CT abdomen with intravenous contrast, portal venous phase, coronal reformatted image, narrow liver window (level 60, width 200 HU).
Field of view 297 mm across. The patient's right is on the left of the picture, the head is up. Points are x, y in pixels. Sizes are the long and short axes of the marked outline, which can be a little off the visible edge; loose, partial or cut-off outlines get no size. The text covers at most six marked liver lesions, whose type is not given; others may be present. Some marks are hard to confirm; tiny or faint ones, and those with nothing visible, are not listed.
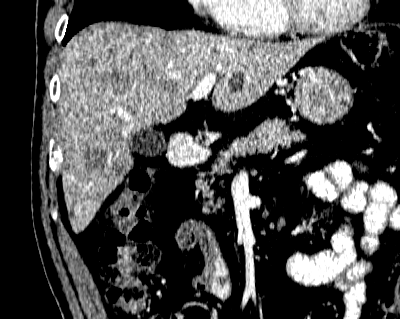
FINDINGS: Six marked liver lesions are seen on this plane. (1) 23 by 18 mm oval hypoattenuating focal lesion in the right liver lobe, at (118, 82). (2) Poorly enhancing, hypoattenuating lesion, in the right liver lobe, at (93, 158). This plane passes near its edge. (3) Hypoattenuating focal lesion in the liver, at (167, 89). This plane passes near its edge. (4) 17 by 11 mm oval hypoattenuating lesion in the left lobe, at (236, 82). (5) Hypoattenuating lesion, 5 mm, in the right lobe, at (93, 62). (6) Hypoattenuating focal lesion in the right hepatic lobe, at (71, 216). Lesion 5 is too small to characterize. Lesion 1 measures about 65 HU against about 85 HU in the liver around it.
Impression: Multiple liver lesions in both lobes. All are hypoattenuating to the liver.